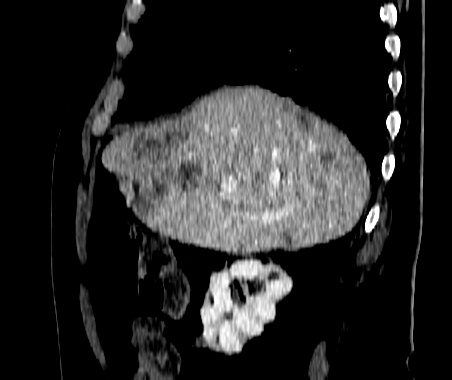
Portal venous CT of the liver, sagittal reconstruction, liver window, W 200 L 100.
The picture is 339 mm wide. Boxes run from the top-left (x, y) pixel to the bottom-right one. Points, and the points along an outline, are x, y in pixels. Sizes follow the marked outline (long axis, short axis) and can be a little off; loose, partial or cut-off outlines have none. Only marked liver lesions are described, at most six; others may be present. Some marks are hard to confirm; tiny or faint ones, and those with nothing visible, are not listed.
This plane shows at least four marked liver lesions. (1) Large hypoattenuating mass lesion, in the liver, at (152, 146). (2) 14 by 11 mm hypoattenuating focal lesion in the right lobe, toward the back, outline 296,112 308,112 308,127 299,127 296,119. (3) 10 by 9 mm rounded hypoattenuating focal lesion in the right hepatic lobe, toward the back, outline 322,152 331,152 332,159 329,160 329,163 323,163 323,160 321,159. (4) Hypoattenuating lesion, 10 by 7 mm, in the right lobe, outline 284,236 291,236 291,239 293,240 291,247 286,247 286,244 284,243. Lesion 1 measures about 80 HU against about 105 HU in the liver around it. It could be a cluster of lesions or two adjacent lesions that have merged.